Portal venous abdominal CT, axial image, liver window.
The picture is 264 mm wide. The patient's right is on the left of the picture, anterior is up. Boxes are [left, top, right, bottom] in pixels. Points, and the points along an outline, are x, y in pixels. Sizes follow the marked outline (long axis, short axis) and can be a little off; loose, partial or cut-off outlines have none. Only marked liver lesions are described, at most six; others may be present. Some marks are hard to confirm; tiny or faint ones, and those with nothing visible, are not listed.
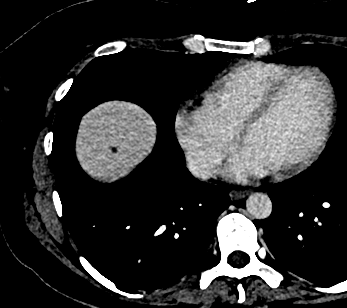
There is a hypoattenuating focal lesion in the right hepatic lobe, measuring about 6 mm. At this size it is too small to characterize. Its outline runs through 111,147 116,147 117,151 114,153 112,152 110,149.